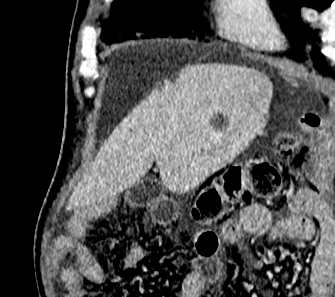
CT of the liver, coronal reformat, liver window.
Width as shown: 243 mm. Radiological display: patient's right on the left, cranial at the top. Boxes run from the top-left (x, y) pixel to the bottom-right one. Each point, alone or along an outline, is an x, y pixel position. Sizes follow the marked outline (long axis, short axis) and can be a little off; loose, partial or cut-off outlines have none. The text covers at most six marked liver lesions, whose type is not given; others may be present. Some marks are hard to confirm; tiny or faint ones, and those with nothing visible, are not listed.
Two focal liver lesions are marked on this plane. (1) Rounded hypoattenuating lesion, 1.5 x 1.5 cm, in the left lobe, within (209, 111) to (228, 131). (2) Hypoattenuating focal lesion, in the left liver lobe, at (175, 79). Only its margin lies in this plane. Lesion 1 is hypoattenuating to the liver parenchyma by about 40 HU (35 versus 75 HU).